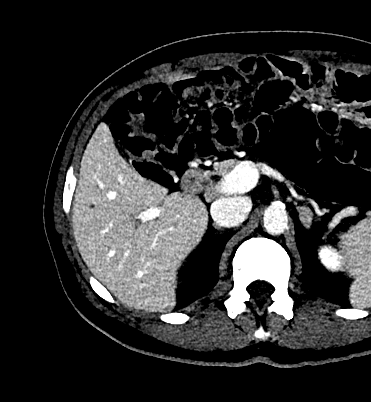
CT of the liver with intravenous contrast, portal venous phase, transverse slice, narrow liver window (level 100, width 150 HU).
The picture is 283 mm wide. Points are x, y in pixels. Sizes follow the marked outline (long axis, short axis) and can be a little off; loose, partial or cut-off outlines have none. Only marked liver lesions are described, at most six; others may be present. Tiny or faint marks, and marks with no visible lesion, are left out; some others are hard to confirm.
{"findings": "This slice shows a hypoattenuating lesion in the right liver lobe, about 3 mm. At this size it is too small to characterize.", "position": "(92, 206).", "impression": "Hypoattenuating lesion in the right liver lobe, up to 3 mm here."}